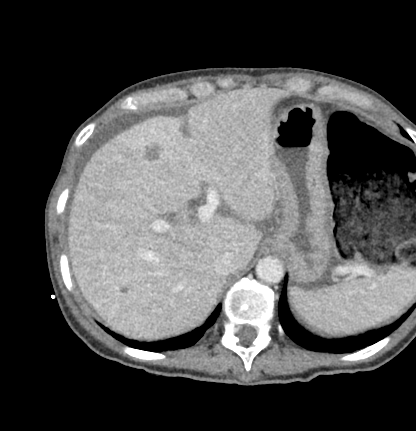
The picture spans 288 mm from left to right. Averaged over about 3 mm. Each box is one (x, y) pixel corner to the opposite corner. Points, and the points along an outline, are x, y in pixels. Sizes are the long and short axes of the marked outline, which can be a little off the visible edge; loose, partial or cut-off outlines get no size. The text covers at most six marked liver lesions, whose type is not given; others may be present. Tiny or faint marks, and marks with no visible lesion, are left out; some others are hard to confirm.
Portal venous liver CT, axial slice, soft-tissue window.
This slice shows two marked liver lesions. (1) Rounded hypoattenuating lesion, 12 x 11 mm, in the liver, within (144, 145) to (159, 160). (2) Hypoattenuating lesion, in the right liver lobe, toward the back, at (123, 289). This slice passes near its upper end. Lesion 1 measures about 65 HU against about 135 HU in the liver around it. It is well circumscribed.